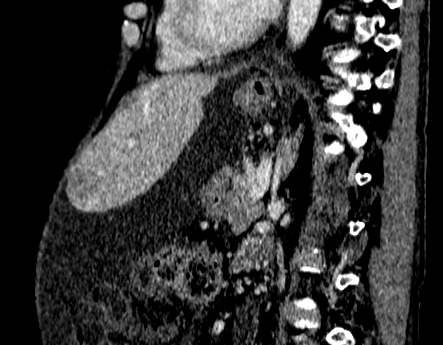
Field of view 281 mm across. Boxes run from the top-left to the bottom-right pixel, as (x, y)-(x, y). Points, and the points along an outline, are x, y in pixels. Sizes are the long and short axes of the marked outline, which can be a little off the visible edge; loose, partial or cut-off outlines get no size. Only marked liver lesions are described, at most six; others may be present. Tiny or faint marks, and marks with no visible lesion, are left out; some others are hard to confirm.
Portal venous liver CT, sagittal reconstruction, liver window, W 200 L 90.
FINDINGS: Two focal liver lesions are marked on this plane. (1) 23 x 19 mm faintly hypoattenuating lesion in the left liver lobe, within (69, 167)-(98, 201). (2) Hypoattenuating focal lesion in the left hepatic lobe, at (132, 95). Lesion 1 measures about 85 HU against about 100 HU in the liver around it.
Impression: Two liver lesions in the left lobe on this plane.